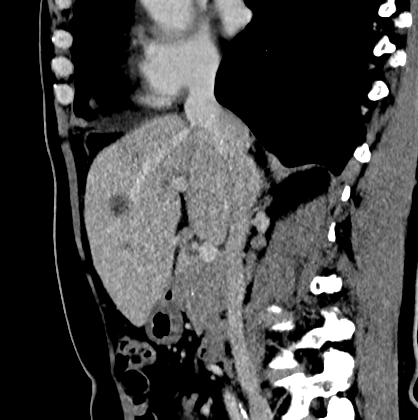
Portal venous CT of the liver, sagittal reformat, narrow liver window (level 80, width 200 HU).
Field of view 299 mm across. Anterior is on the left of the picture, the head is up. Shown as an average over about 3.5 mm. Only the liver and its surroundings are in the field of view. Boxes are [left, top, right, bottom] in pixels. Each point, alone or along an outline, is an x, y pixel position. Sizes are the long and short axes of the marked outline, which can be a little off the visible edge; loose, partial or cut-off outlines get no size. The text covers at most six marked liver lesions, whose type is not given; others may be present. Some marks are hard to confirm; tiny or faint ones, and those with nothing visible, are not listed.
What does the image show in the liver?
A hypoattenuating, poorly enhancing focal lesion is seen in the left hepatic lobe; it measures about 17 by 15 mm on this plane.
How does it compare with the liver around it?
It measures about 50 HU against about 100 HU in the liver around it.
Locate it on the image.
It lies within [109, 194, 129, 216].